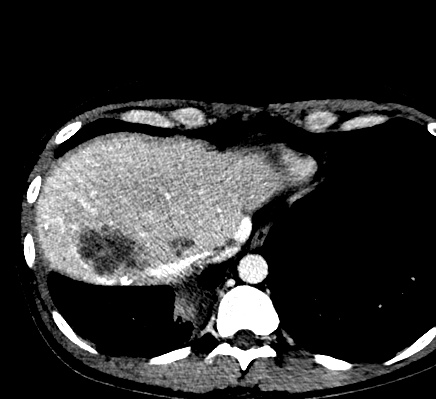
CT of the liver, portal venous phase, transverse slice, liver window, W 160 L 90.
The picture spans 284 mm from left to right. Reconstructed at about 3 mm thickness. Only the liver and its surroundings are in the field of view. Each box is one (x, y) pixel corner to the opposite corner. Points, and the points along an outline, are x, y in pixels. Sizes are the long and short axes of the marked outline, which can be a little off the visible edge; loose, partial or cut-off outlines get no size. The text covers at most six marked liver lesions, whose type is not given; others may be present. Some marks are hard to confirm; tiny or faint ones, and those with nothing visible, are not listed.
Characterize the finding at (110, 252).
Hypoattenuating mass lesion in the right lobe, posteriorly. It is hypoattenuating to the liver parenchyma by about 65 HU (55 versus 120 HU). It is partially enhancing, ranging from about 35 to 100 HU.
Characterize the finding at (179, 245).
Ovoid hypoattenuating lesion in the liver, about 16 x 11 mm. Its attenuation is about 70 HU; the adjacent liver is about 120 HU.